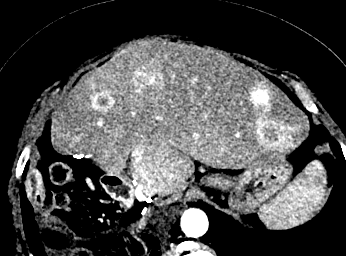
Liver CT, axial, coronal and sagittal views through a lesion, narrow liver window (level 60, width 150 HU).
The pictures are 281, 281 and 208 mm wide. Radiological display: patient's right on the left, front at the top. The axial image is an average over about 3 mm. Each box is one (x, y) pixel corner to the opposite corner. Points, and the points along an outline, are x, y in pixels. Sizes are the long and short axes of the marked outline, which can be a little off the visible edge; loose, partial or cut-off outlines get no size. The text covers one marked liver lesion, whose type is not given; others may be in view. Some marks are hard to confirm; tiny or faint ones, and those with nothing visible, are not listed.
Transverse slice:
There is a rounded hyperattenuating focal lesion in the liver, measuring about 1.7 x 1.6 cm. It is hyperattenuating to the liver parenchyma by about 20 HU (90 versus 70 HU). Outline: 96,94 106,94 110,96 111,104 107,109 96,110 93,108 93,97.
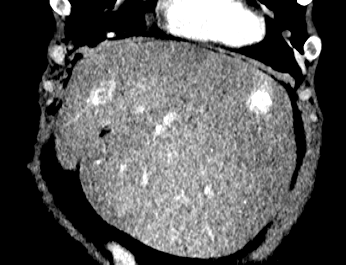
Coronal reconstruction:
It lies at (103, 94).
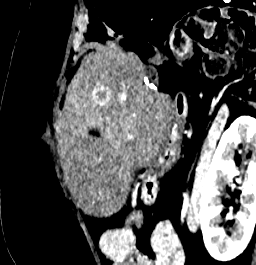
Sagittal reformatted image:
Location on the image: (101, 94).
IMPRESSION: Rounded hyperattenuating focal lesion in the liver.